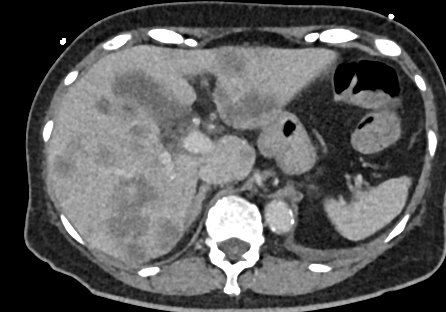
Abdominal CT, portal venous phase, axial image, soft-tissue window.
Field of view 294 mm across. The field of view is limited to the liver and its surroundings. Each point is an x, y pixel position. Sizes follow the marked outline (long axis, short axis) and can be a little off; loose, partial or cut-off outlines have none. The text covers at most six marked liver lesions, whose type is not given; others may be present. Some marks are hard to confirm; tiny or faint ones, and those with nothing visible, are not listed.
FINDINGS: There are seven marked areas on this slice; they are parts of five liver lesions. (1a) Hypoattenuating part, in the right lobe, posteriorly, at (127, 222). (2) Hypoattenuating lesion in the right liver lobe, at (65, 165). (3) 39 x 21 mm hypoattenuating, poorly enhancing lesion in the liver, at (253, 106). (4) Hypoattenuating mass lesion, mainly in the right lobe, at (125, 110). (5a) Rounded poorly enhancing, hypoattenuating part, 23 x 20 mm, in the left lobe, abutting the liver capsule, at (232, 62). (1b) 24 x 17 mm ovoid poorly enhancing, hypoattenuating part mainly in the right lobe, at (168, 232). Part 1a's attenuation is about 55 HU; the adjacent liver is about 100 HU. It is partially enhancing, ranging from about 30 to 90 HU.
Summary: Multiple liver lesions in both lobes. All are hypoattenuating to the liver.